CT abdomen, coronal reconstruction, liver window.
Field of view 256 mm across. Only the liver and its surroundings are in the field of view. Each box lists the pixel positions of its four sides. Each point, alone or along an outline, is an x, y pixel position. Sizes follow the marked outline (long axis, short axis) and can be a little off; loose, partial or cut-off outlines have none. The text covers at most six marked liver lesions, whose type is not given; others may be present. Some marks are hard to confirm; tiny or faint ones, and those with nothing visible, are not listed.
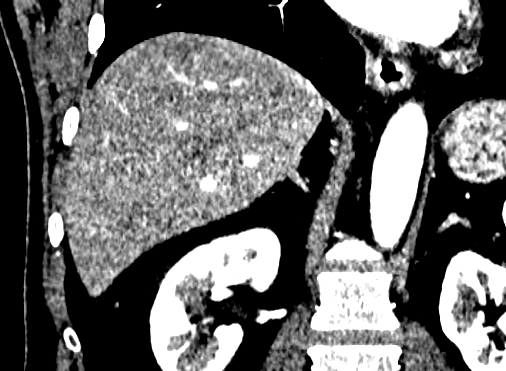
On this image: Hypoattenuating focal lesion in the right liver lobe, about 14 x 11 mm. It measures about 60 HU against about 95 HU in the liver around it. Its outline runs through (187, 39) (196, 41) (198, 48) (189, 60) (180, 60) (174, 54) (173, 47) (175, 43) (186, 41).
IMPRESSION: Hypoattenuating focal lesion, 1.4 cm, in the right liver lobe.